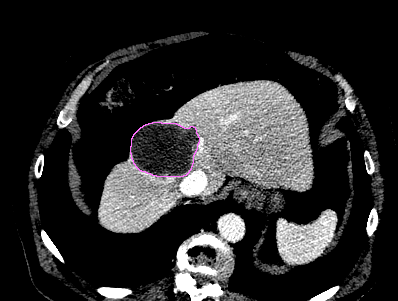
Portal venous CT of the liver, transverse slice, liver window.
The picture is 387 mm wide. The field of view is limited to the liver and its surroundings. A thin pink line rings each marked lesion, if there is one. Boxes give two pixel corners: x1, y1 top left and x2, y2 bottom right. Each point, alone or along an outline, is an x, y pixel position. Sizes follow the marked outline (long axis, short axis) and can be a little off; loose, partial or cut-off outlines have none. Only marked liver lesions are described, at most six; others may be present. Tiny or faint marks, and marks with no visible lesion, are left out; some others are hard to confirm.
On this image: There is a rounded hypoattenuating focal lesion in the liver, subcapsular, measuring about 68 by 58 mm. It measures about 20 HU against about 105 HU in the liver around it.
Summary: Rounded hypoattenuating focal lesion in the liver, up to 6.8 cm here.